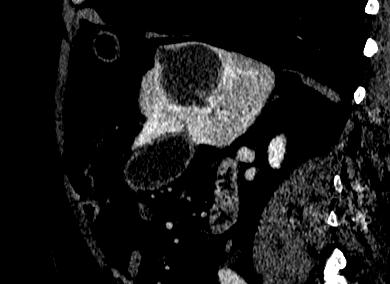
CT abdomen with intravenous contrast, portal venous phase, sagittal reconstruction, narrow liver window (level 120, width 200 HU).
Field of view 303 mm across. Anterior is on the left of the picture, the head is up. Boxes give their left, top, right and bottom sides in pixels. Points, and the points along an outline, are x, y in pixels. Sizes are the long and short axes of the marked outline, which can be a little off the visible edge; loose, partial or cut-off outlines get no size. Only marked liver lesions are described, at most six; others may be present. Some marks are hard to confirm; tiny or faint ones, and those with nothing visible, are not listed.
Findings: Hypoattenuating mass lesion in the liver, about 55 by 54 mm. Its attenuation is about 40 HU; the adjacent liver is about 135 HU. It is well defined. Location on the image: left=159, top=44, right=220, bottom=106.
Conclusion: Hypoattenuating mass lesion in the liver, up to 5.5 cm here.